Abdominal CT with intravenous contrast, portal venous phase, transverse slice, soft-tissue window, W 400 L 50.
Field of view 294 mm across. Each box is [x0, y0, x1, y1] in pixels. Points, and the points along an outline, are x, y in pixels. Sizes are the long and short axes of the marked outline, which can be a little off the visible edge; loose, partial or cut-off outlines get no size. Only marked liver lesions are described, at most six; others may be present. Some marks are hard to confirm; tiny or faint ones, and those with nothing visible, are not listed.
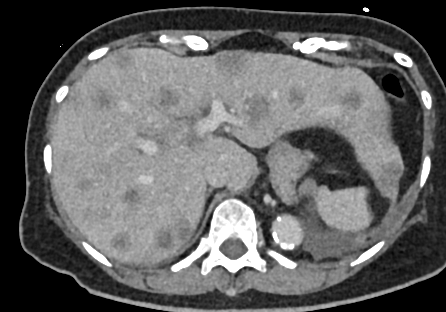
- Findings: There are at least 14 marked areas on this slice; they are parts of at least 11 liver lesions. (1a) Hypoattenuating part, 28 by 18 mm, in the liver, within [153, 217, 193, 250]. (2) Hypoattenuating, poorly enhancing lesion, 22 by 20 mm, in the liver, within [242, 93, 271, 124]. (3) Round hypoattenuating, poorly enhancing focal lesion, 22 by 18 mm, in the left lobe, within [215, 51, 247, 78]. (4) Poorly enhancing, hypoattenuating focal lesion, 20 by 16 mm, in the left hepatic lobe, within [379, 162, 401, 190]. (1b) Hypoattenuating part in the right hepatic lobe, at (134, 198). (1c) Rounded hypoattenuating part, 15 by 14 mm, in the right lobe, toward the back, within [110, 231, 132, 251].
- Appearance: Part 1a's attenuation is about 60 HU; the adjacent liver is about 100 HU. It enhances only in part, measuring from about 25 to 85 HU.
- Impression: Multiple liver lesions in both lobes. All are hypoattenuating to the liver.